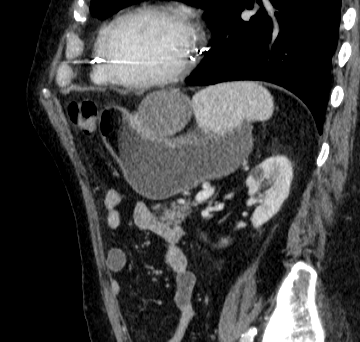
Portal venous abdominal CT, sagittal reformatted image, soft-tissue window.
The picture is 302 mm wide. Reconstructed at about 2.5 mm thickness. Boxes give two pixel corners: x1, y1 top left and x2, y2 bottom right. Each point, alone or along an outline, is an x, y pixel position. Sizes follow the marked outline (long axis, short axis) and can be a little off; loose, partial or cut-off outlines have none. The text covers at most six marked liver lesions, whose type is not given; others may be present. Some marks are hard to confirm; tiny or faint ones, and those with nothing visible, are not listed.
On this image: Lesion in the left liver lobe, about 48 x 38 mm. It lies within x1=138 y1=90 x2=191 y2=132.
Impression: Lesion in the left liver lobe, up to 4.8 cm here.